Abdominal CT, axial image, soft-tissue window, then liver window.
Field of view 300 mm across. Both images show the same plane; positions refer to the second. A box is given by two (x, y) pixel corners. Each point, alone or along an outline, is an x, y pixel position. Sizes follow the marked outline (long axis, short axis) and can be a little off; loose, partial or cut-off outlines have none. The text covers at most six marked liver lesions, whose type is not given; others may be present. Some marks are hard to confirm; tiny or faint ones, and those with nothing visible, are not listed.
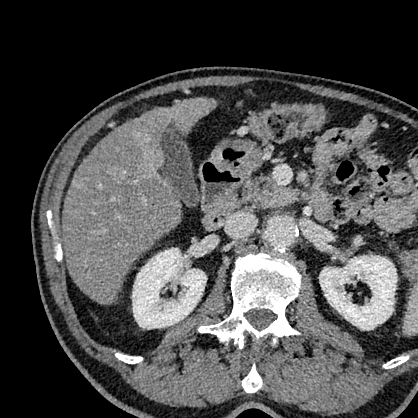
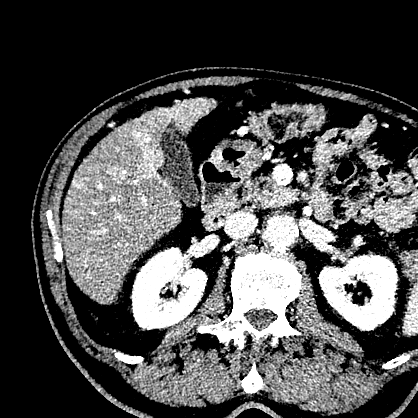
Findings: There is a hyperattenuating lesion in the right hepatic lobe. Its attenuation is about 85 HU; the adjacent liver is about 60 HU. It lies at (149, 165).
Conclusion: Hyperattenuating lesion in the right hepatic lobe.